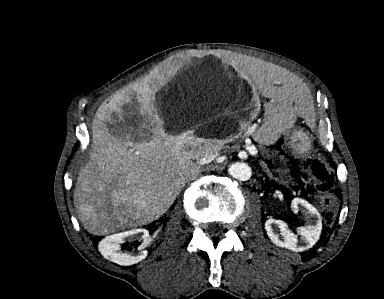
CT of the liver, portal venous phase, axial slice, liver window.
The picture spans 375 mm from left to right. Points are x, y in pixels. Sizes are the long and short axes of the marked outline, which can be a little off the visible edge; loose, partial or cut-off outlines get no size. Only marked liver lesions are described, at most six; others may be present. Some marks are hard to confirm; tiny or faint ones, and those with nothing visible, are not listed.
FINDINGS: This slice shows at least three marked liver lesions. (1) Hypoattenuating lesion, 106 x 83 mm, mostly in the left hepatic lobe, at (204, 94). (2) 53 x 45 mm hypoattenuating mass mainly in the right lobe, at (128, 123). (3) Hypoattenuating lesion in the liver, at (188, 147). Lesion 1 measures about 35 HU against about 95 HU in the liver around it. It enhances only in part, measuring from about 25 to 85 HU. It is well defined.
Summary: Multiple liver lesions in both lobes, up to 10.6 cm here. All are hypoattenuating to the liver.